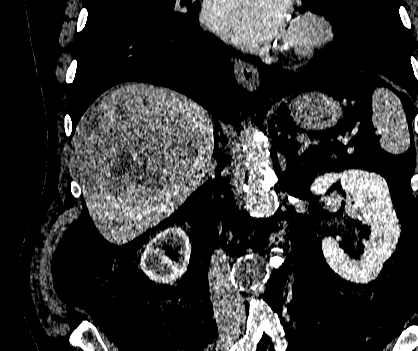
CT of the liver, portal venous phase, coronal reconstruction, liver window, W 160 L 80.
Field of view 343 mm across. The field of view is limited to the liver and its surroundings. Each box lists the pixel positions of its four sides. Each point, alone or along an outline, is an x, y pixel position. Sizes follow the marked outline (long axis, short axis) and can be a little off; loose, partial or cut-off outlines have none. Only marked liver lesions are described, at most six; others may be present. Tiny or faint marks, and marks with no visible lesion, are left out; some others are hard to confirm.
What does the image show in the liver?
There is a large hypoattenuating lesion in the right lobe.
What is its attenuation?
It measures about 65 HU against about 85 HU in the liver around it.
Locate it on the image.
It lies at (138, 144).